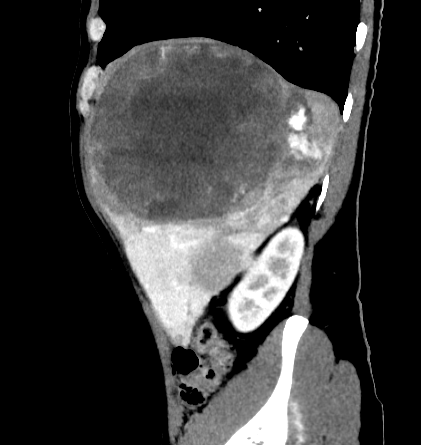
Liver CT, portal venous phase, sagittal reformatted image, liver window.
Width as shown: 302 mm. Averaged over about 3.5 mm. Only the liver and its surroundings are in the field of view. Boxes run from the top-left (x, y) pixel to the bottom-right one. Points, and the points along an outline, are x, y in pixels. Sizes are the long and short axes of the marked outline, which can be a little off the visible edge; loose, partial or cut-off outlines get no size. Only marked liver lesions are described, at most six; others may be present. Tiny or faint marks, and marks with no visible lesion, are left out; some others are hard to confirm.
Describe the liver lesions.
This plane shows two marked liver lesions. (1) Large poorly enhancing, hypoattenuating lesion mostly in the right hepatic lobe, subcapsular, at (188, 129). (2) Mass lesion, 4.4 x 3.7 cm, in the right liver lobe, within (190, 232) to (241, 292).
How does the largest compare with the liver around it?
Lesion 1 is hypoattenuating to the liver parenchyma by about 55 HU (40 versus 95 HU).